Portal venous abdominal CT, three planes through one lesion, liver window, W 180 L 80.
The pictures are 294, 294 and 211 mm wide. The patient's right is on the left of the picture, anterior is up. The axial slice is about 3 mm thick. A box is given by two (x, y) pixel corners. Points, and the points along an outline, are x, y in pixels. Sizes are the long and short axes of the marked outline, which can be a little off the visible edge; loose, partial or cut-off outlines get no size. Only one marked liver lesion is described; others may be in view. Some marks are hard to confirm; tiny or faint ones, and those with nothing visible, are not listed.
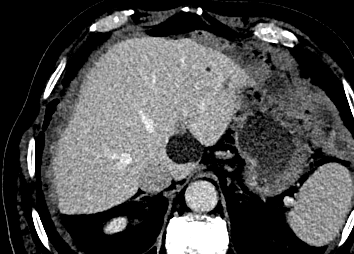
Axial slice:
Hypoattenuating focal lesion in the liver, about 2.9 x 2.7 cm. It measures about 15 HU against about 100 HU in the liver around it. It is well circumscribed. Its bounding box is (167, 132)-(200, 163).
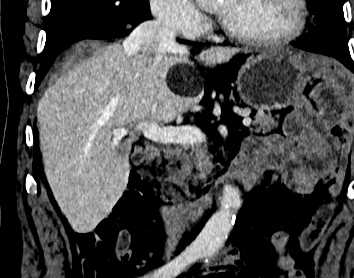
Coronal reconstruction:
3.2 x 2.8 cm. It lies within (167, 63)-(201, 97).
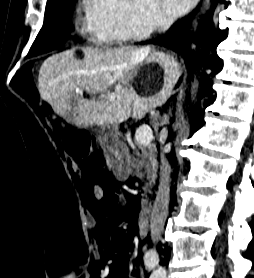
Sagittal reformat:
3.1 x 2.6 cm. Its bounding box is (132, 61)-(163, 97).
Conclusion: The lesion has a longest axial diameter of 29 mm over all slices, spans 30 mm from top to bottom and holds about 12 mL.